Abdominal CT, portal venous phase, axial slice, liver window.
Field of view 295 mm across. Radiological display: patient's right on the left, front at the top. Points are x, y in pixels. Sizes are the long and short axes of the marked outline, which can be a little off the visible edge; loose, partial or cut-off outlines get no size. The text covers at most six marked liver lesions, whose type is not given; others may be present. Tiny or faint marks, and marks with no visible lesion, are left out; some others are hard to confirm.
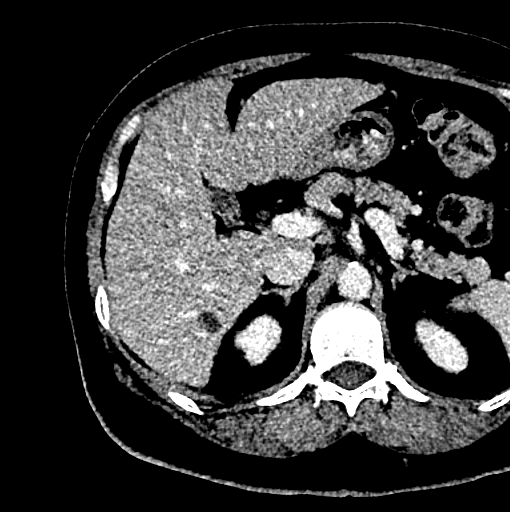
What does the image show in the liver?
This slice shows an ovoid hypoattenuating lesion in the right hepatic lobe, about 14 x 11 mm.
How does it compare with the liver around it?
Its attenuation is about 10 HU; the adjacent liver is about 80 HU. It is well defined.
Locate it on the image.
Position: (209, 322).